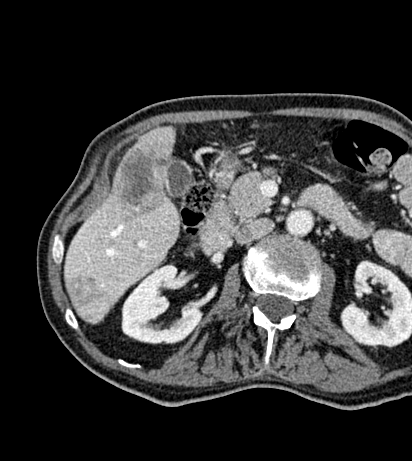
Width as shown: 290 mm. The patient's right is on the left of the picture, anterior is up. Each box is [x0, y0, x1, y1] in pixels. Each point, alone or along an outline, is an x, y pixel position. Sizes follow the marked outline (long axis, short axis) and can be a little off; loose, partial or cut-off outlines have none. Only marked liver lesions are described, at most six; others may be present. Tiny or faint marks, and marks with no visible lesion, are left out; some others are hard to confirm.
Abdominal CT, portal venous phase, axial image, abdominal window (level 50, width 350 HU).
On this image: Three focal liver lesions are marked on this slice. (1) 4.5 x 3.0 cm oval hypoattenuating lesion in the right hepatic lobe, within [117, 150, 162, 213]. (2) Hypoattenuating lesion, 2.7 x 2.2 cm, in the right hepatic lobe, within [69, 277, 104, 307]. (3) Hypoattenuating focal lesion, in the right lobe, toward the back, at (90, 316). Lesion 1's attenuation is about 55 HU; the adjacent liver is about 115 HU. It enhances only in part, measuring from about 20 to 105 HU.
Summary: Multiple liver lesions in the right lobe, up to 4.5 cm here. All are hypoattenuating to the liver.